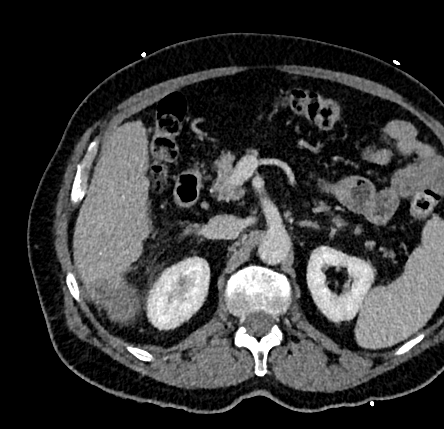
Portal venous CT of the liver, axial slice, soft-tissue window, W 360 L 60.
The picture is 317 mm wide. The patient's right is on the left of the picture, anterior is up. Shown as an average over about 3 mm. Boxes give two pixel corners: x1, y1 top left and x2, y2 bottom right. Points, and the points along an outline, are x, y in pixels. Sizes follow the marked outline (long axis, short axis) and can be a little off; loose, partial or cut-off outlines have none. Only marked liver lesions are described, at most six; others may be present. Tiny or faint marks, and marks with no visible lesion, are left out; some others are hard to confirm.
A poorly enhancing, hypoattenuating lesion is seen in the right lobe, posteriorly. This slice passes near its lower end. Its attenuation is about 45 HU; the adjacent liver is about 85 HU. Location on the image: (114, 297).